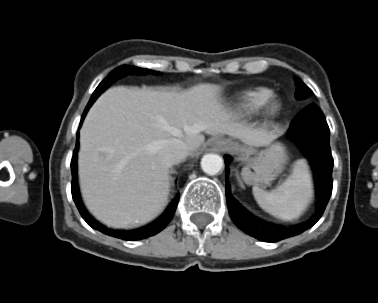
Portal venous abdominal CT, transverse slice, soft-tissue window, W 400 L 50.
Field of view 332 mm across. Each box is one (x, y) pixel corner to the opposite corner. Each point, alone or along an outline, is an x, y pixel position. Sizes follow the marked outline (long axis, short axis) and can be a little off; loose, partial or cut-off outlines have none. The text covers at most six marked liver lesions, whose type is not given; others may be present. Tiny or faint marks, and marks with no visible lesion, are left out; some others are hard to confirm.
Findings: Hypoattenuating lesion in the right hepatic lobe. Position: (102, 154).
Impression: Hypoattenuating lesion in the right hepatic lobe on this slice.